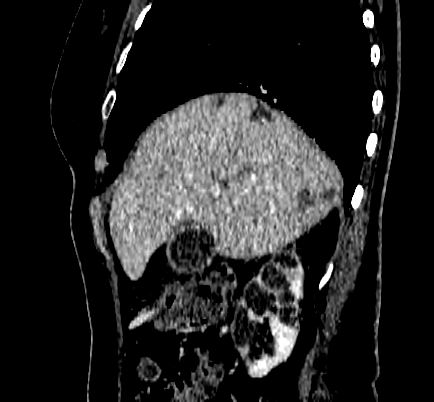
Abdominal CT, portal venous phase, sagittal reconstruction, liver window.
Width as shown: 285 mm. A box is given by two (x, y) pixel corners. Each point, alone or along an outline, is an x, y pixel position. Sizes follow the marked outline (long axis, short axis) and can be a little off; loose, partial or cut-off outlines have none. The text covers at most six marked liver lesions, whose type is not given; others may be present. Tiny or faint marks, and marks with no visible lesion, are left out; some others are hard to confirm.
{"findings": "This plane shows four marked liver lesions. (1) 15 by 14 mm hypoattenuating lesion in the right lobe, abutting the liver capsule, within (251, 104)-(272, 124). (2) Poorly enhancing, hypoattenuating focal lesion, 16 by 12 mm, in the right hepatic lobe, toward the back, within (298, 189)-(315, 212). (3) 7 mm hypoattenuating lesion in the right liver lobe, within (215, 98)-(223, 106). (4) Hypoattenuating lesion, in the right lobe, posteriorly, at (327, 195). This plane passes near its edge. At this size, lesion 3 is too small to characterize.", "appearance": "Lesion 1 measures about 40 HU against about 105 HU in the liver around it. Its margin is well defined.", "impression": "Multiple liver lesions in the right lobe, up to 1.6 cm here. All are hypoattenuating to the liver."}